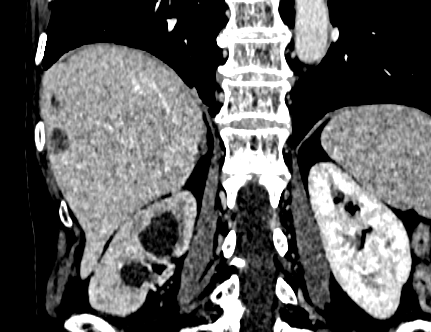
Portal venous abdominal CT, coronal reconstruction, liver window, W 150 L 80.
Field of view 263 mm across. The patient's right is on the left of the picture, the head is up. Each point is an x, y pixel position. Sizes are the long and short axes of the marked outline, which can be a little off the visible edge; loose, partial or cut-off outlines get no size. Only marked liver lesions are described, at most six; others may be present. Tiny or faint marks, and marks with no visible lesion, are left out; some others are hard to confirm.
Two marked liver lesions are seen on this plane. (1) Oval hypoattenuating lesion in the right hepatic lobe, at (58, 140). Only its margin lies in this plane. (2) Hypoattenuating focal lesion, 9 mm, in the right hepatic lobe, at (57, 104). Lesion 1 is hypoattenuating to the liver parenchyma by about 60 HU (40 versus 100 HU). Its margin is well defined.